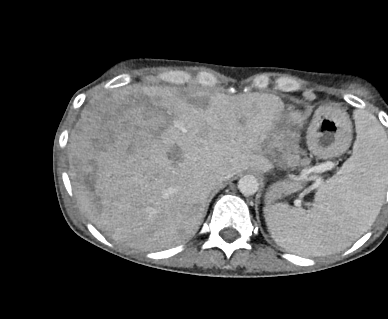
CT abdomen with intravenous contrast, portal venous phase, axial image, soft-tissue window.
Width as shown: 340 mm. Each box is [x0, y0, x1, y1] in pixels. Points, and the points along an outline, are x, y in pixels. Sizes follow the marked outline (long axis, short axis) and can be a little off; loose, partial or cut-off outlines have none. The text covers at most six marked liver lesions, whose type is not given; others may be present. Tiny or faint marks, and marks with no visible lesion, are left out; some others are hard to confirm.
On this image: This slice shows six marked areas, which belong to four liver lesions. (1a) Large hypoattenuating part, mainly in the right lobe, at (141, 118). (1b) Lobulated hypoattenuating part in the right hepatic lobe, at (86, 171). (2) Poorly enhancing, hypoattenuating focal lesion, 19 x 15 mm, in the right lobe, outline 174,144 178,145 181,148 183,154 183,160 176,165 171,164 166,153 168,148. (1c) Lobulated hypoattenuating, poorly enhancing part, 27 x 9 mm overall, in the liver, outline 180,91 186,91 194,98 204,96 208,99 207,104 204,106 194,104 180,97 178,95. (3) Hypoattenuating lesion, 7 mm, in the left liver lobe, outline 242,117 245,119 244,124 240,124 238,122 238,120. (4) Hypoattenuating lesion, in the liver, at (181, 231). At this size, lesion 3 is too small to characterize. Part 1a is hypoattenuating to the liver parenchyma by about 20 HU (70 versus 90 HU).
IMPRESSION: Multiple liver lesions in both lobes. All are hypoattenuating to the liver.